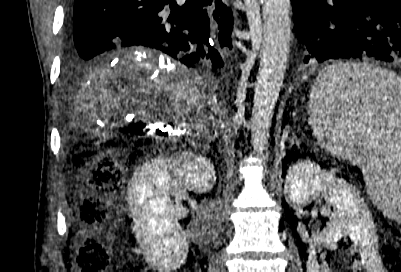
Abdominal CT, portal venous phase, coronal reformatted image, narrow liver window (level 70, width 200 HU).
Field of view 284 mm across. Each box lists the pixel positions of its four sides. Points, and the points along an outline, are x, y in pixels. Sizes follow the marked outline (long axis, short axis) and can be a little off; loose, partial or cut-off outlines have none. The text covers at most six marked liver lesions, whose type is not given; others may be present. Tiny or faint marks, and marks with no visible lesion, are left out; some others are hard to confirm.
Description: A lobulated hypoattenuating mass is seen in the right liver lobe. It is hypoattenuating to the liver parenchyma by about 25 HU (40 versus 65 HU). It is heterogeneous, ranging from about 15 to 70 HU. Its outline is notched, as when neighboring lesions touch. A markedly hyperattenuating focus of over 1000 HU lies within it at (129, 114). Position: (133, 91).
Conclusion: Lobulated hypoattenuating mass in the right liver lobe on this plane.